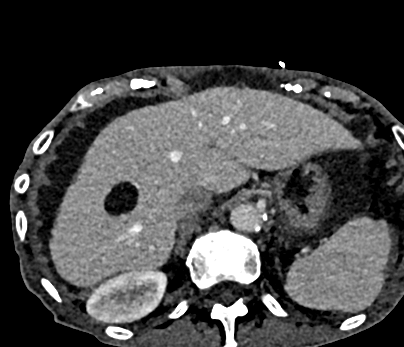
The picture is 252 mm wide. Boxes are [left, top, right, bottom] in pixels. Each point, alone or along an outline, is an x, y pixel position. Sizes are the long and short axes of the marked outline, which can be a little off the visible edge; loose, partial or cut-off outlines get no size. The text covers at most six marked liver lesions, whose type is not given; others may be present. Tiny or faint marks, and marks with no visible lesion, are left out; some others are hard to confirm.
CT abdomen with intravenous contrast, portal venous phase, transverse slice, liver window, W 200 L 100.
Description: A hypoattenuating focal lesion is seen in the right hepatic lobe; it measures about 22 x 17 mm on this slice. Its attenuation is about 10 HU; the adjacent liver is about 110 HU. Its margin is well defined. Outline: 121,183 128,183 133,187 135,191 135,202 130,210 113,214 106,207 106,199 112,189.
Conclusion: Hypoattenuating focal lesion in the right hepatic lobe, 2.2 cm on this slice.